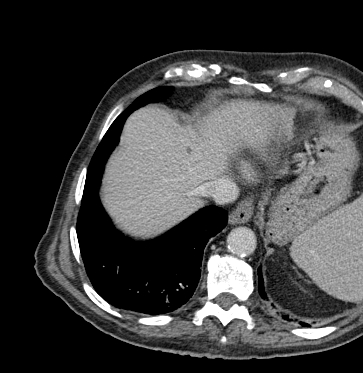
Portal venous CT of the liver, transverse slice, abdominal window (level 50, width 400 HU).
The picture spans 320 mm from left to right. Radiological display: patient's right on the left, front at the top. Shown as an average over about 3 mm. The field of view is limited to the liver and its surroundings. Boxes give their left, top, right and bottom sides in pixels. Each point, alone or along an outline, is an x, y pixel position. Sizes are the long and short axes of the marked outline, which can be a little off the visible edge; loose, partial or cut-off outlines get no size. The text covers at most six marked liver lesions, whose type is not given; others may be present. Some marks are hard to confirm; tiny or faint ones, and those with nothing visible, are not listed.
- Findings: A hypoattenuating lesion is seen in the liver; it measures about 6 mm on this slice. At this size it is too small to characterize.
- Position: Its bounding box is left=186, top=147, right=191, bottom=153.
- Impression: Hypoattenuating lesion in the liver, 6 mm on this slice.